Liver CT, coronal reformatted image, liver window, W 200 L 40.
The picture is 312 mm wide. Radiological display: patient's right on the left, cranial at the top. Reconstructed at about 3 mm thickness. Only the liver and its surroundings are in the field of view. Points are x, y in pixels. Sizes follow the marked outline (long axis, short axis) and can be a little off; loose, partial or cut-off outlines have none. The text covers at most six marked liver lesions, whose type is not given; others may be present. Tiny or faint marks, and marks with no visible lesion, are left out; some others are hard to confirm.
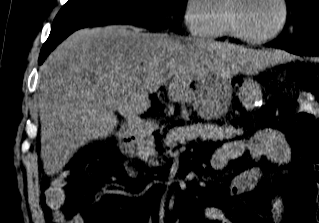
Findings: This plane shows a lesion in the left liver lobe. It lies at (208, 95).
Summary: Lesion in the left liver lobe on this plane.